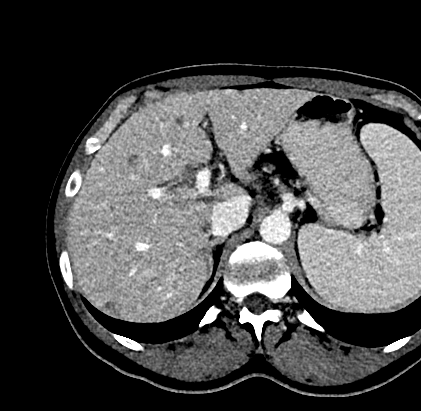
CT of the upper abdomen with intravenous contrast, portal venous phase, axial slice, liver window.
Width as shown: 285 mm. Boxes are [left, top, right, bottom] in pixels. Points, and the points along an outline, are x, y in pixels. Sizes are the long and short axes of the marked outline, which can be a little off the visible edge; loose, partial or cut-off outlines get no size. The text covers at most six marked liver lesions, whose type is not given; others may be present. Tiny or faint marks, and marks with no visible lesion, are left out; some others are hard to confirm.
FINDINGS: At least two marked liver lesions are seen on this slice. (1) Hypoattenuating lesion, 8 mm, in the right liver lobe, posteriorly, outline 109,301 114,302 116,305 113,311 108,311 104,307. (2) Hypoattenuating focal lesion, 6 by 4 mm, in the right liver lobe, within [129, 156, 136, 162]. Lesion 2 is too small to characterize.
Summary: Multiple liver lesions in the right lobe, up to 8 mm here.